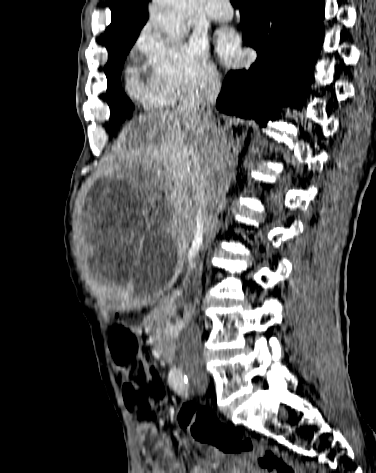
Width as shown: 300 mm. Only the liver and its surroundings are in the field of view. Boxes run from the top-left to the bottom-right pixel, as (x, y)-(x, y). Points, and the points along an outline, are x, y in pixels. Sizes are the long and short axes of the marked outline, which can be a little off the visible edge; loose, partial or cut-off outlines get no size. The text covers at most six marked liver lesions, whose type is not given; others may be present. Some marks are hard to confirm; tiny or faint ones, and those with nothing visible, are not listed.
CT of the liver, portal venous phase, sagittal reformat, narrow liver window (level 70, width 180 HU).
- Findings: This plane shows a large hypoattenuating mass mostly in the left hepatic lobe.
- Appearance: Its attenuation is about 45 HU; the adjacent liver is about 85 HU. It is partially enhancing, ranging from about 30 to 85 HU. It may consist of adjoining lesions.
- Position: (132, 218).
- Impression: Large hypoattenuating mass mostly in the left hepatic lobe.